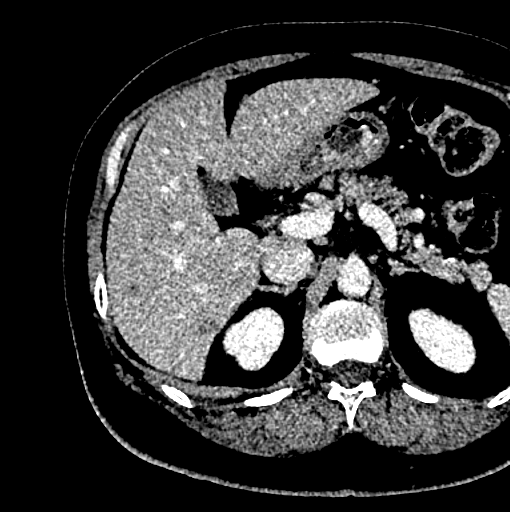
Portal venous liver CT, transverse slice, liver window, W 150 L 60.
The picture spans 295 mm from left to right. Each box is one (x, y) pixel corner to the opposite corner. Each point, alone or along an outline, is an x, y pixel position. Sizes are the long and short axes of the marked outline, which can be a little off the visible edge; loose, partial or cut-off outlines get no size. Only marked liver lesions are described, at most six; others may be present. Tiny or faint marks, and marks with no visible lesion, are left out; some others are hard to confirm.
Two marked liver lesions are seen on this slice. (1) Ovoid hypoattenuating lesion, 12 x 9 mm, in the right hepatic lobe, within (197, 317) to (217, 333). (2) 5 mm hypoattenuating focal lesion in the right lobe, within (129, 284) to (137, 292). Lesion 2 is too small to characterize. Lesion 1 measures about 55 HU against about 80 HU in the liver around it.